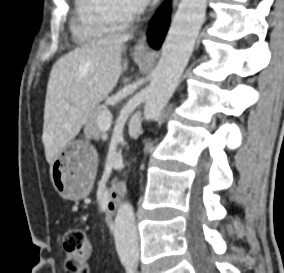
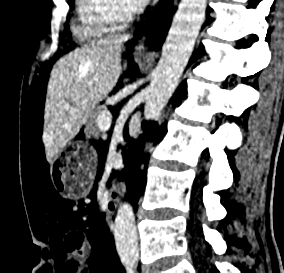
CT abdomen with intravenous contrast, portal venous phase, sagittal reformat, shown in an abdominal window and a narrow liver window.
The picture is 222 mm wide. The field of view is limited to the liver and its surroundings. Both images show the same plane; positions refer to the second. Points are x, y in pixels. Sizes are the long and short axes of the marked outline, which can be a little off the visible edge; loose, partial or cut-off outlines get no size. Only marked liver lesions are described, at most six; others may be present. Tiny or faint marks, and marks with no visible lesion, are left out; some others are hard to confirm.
Hyperattenuating lesion in the left liver lobe. It is hyperattenuating to the liver parenchyma by about 30 HU (140 versus 110 HU). It lies at (48, 141).